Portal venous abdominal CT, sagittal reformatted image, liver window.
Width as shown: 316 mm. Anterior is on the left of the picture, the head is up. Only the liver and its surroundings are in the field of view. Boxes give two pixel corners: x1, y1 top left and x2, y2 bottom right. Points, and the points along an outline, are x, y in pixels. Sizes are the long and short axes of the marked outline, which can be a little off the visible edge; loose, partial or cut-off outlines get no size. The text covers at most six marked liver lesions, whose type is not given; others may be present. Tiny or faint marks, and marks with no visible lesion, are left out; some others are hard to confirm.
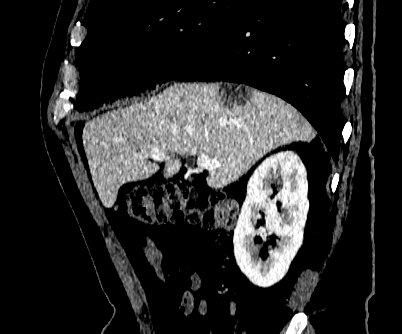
- Findings: A rounded hypoattenuating, poorly enhancing focal lesion is seen in the right liver lobe; it measures about 28 x 24 mm on this plane.
- Appearance: Its attenuation is about 35 HU; the adjacent liver is about 110 HU.
- Position: x1=218 y1=82 x2=251 y2=109.
- Impression: Rounded hypoattenuating, poorly enhancing focal lesion in the right liver lobe, 2.8 cm on this plane.